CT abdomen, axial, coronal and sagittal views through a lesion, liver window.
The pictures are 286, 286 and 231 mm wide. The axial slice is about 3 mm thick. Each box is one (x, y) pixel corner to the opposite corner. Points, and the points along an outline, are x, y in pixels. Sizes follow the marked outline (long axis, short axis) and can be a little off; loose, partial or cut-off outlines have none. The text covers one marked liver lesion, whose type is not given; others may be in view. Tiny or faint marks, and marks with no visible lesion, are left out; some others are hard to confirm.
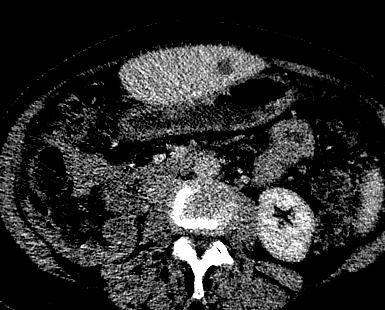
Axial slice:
A rounded hypoattenuating focal lesion is seen in the liver; it measures about 1.4 x 1.3 cm on this slice. It is hypoattenuating to the liver parenchyma by about 45 HU (45 versus 90 HU). It lies within (215, 58) to (232, 75).
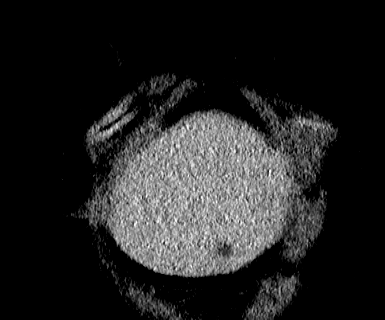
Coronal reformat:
1.4 x 1.2 cm. Location on the image: (215, 242) to (232, 257).
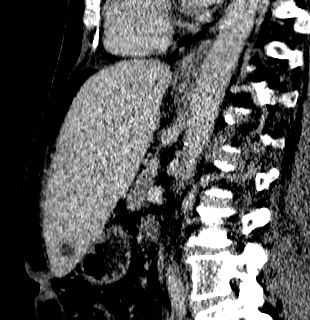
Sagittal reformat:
1.4 x 1.3 cm. Position: (58, 242) to (75, 257).
Conclusion: The lesion has a longest axial diameter of 14 mm over all slices, spans 13 mm from top to bottom and holds about 1.3 mL.